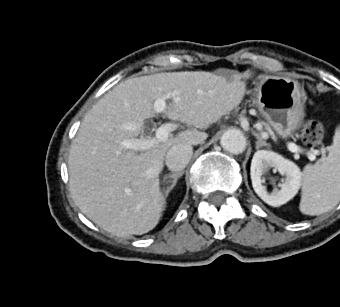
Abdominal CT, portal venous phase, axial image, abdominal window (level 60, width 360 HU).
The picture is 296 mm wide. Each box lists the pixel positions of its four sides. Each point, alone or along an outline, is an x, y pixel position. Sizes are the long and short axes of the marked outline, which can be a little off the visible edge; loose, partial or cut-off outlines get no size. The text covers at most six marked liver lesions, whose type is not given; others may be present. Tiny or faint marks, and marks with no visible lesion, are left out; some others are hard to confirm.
This slice shows a hypoattenuating, poorly enhancing focal lesion in the left lobe, subcapsular. It is hypoattenuating to the liver parenchyma by about 60 HU (55 versus 115 HU). It is well circumscribed. It lies at (228, 75).